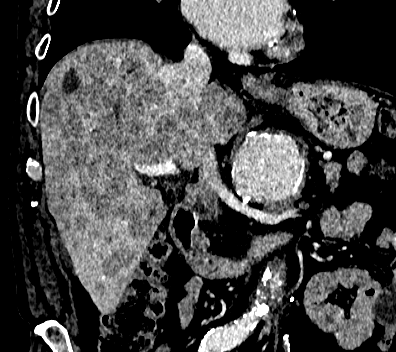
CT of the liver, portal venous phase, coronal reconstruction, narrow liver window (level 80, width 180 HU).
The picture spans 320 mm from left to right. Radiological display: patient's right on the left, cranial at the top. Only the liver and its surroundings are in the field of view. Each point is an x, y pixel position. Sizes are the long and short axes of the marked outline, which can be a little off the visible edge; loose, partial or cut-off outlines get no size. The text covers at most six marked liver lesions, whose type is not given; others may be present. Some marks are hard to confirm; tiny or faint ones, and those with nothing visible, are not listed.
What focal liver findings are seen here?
This plane shows at least seven marked areas that join into one lesion outside it. (1a) Large hypoattenuating part in the right lobe, at (101, 192). (1b) Hypoattenuating part, in the liver, at (228, 119). (1c) Hypoattenuating part, 32 by 23 mm overall, in the right lobe, at (120, 261). (1d) 22 by 16 mm hypoattenuating part in the right liver lobe, at (71, 83). (1e) Hypoattenuating part in the right hepatic lobe, at (100, 285). (1f) Hypoattenuating part in the liver, at (187, 113).
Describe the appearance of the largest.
Part 1a measures about 70 HU against about 90 HU in the liver around it. It may consist of adjoining lesions.